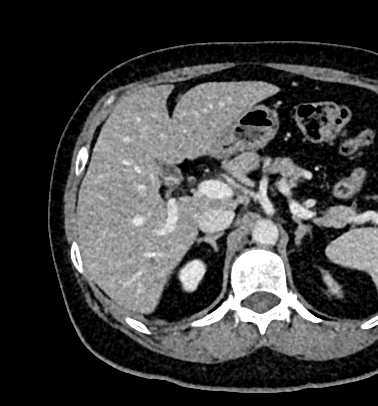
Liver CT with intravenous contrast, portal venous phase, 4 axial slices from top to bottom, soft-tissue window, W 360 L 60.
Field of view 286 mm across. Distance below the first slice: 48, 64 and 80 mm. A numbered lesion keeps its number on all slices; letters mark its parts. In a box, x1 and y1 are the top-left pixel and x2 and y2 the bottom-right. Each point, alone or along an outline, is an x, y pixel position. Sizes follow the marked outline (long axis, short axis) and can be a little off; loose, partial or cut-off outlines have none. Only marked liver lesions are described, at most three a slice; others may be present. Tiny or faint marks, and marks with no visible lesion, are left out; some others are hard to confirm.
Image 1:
(1) There is a hypoattenuating lesion in the right liver lobe, posteriorly. It is larger on the slices below. Location on the image: (153, 260).
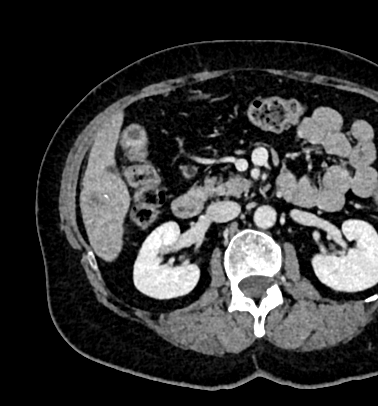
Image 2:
(2) Hypoattenuating lesion in the right liver lobe. It is larger on the slices below. Location on the image: (94, 200).
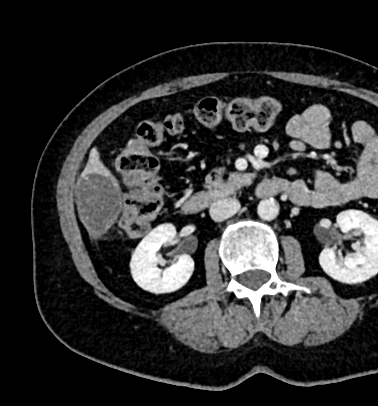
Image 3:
(2) An oval lesion is seen in the right lobe, abutting the liver capsule; it measures about 4.1 x 3.2 cm on this slice. It lies within x1=77 y1=176 x2=121 y2=228.
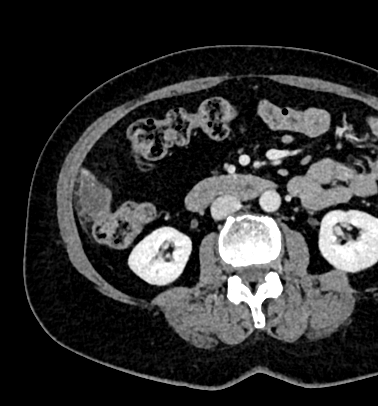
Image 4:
(2) Lesion in the right hepatic lobe, about 3.1 x 2.4 cm. Position: x1=77 y1=178 x2=109 y2=217.
Summary: These slices show two marked liver lesions in the right lobe.